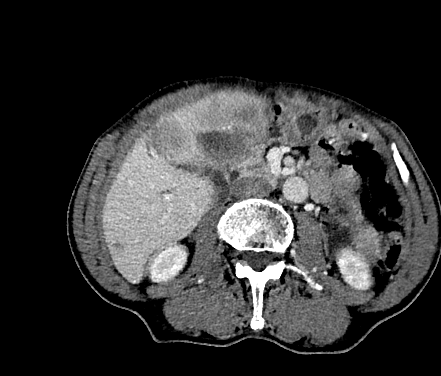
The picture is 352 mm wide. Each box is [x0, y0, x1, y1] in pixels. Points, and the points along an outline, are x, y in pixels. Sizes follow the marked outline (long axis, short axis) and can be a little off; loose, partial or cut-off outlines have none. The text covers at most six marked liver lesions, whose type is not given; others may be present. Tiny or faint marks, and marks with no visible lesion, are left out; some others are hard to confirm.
CT of the liver, portal venous phase, axial slice, liver window, W 180 L 70.
{"findings": "This slice shows four marked areas, which belong to three liver lesions. (1a) Hypoattenuating part mostly in the left hepatic lobe, at (228, 127). It is larger on the slices above. (1b) Round hypoattenuating part, mostly in the right hepatic lobe, at (167, 139). It is larger on the slices above. (2) Hypoattenuating lesion in the left liver lobe, at (303, 118). (3) 8 by 6 mm hypoattenuating lesion in the right hepatic lobe, toward the back, within [113, 242, 123, 249].", "appearance": "Part 1a measures about 65 HU against about 85 HU in the liver around it.", "impression": "Multiple liver lesions in both lobes. All are hypoattenuating to the liver."}